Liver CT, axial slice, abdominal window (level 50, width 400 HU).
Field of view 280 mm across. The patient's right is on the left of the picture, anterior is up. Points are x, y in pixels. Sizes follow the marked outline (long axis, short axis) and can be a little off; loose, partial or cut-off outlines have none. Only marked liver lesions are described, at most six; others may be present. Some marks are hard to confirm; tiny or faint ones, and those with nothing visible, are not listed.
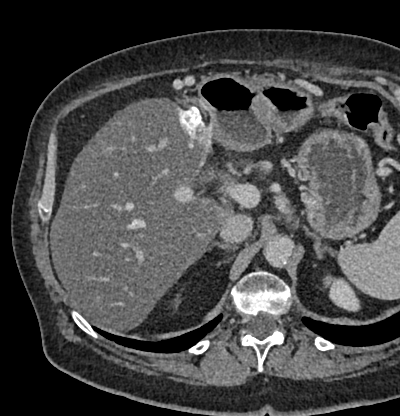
FINDINGS: Hyperattenuating lesion in the liver. Its attenuation is about 180 HU; the adjacent liver is about 35 HU. A markedly hyperattenuating focus of over 500 HU lies within it. Location on the image: (191, 121).
Impression: Hyperattenuating lesion in the liver on this slice.